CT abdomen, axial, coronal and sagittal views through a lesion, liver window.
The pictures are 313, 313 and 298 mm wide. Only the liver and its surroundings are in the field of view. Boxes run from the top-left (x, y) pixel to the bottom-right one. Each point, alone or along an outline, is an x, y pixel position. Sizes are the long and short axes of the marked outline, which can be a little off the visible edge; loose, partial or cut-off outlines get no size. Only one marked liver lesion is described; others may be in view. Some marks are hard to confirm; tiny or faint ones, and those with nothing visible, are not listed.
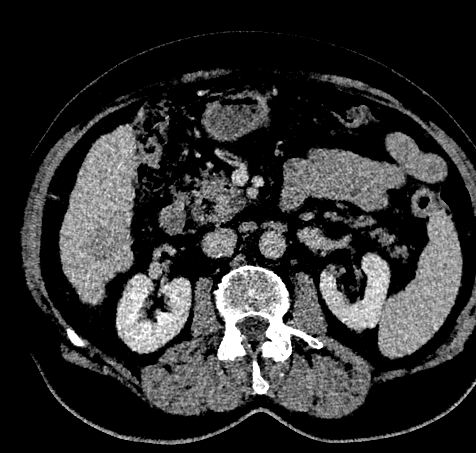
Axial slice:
Slightly hypoattenuating lesion in the right lobe, about 24 x 22 mm. It measures about 65 HU against about 80 HU in the liver around it. Its outline runs through 99,227 104,227 110,230 119,239 119,245 116,250 111,256 102,260 96,260 91,257 84,247 88,236.
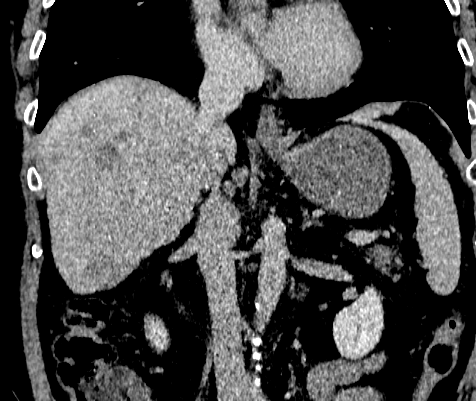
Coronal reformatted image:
It lies at (102, 270).
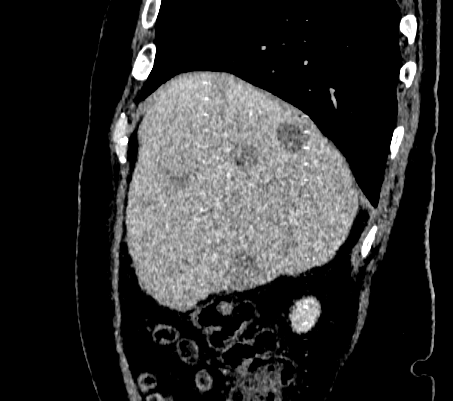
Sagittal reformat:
25 x 22 mm. Outline: 236,252 244,252 245,254 254,257 260,269 260,274 257,279 252,285 246,286 245,288 239,288 234,285 227,276 227,270 232,262 232,257.
Summary: Slightly hypoattenuating lesion in the right lobe.